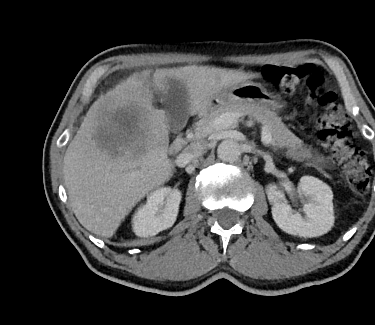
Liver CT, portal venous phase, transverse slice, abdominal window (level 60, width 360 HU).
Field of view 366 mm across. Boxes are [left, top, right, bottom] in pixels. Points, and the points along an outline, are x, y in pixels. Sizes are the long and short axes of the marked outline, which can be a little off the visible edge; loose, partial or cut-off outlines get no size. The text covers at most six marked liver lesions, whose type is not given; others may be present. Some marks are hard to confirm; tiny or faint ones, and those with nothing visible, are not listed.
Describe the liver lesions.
A large hypoattenuating, poorly enhancing mass is seen in the right hepatic lobe. It is larger on the slices above.
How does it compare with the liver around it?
It measures about 45 HU against about 85 HU in the liver around it.
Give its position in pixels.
Position: (122, 132).